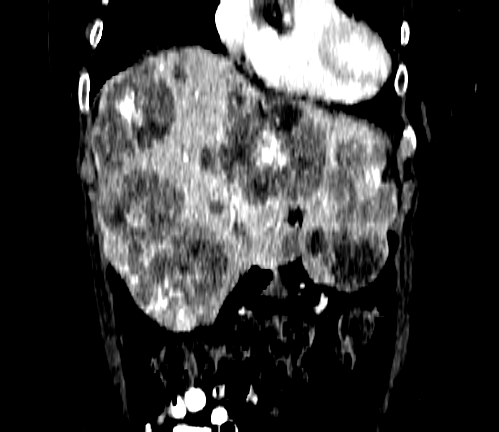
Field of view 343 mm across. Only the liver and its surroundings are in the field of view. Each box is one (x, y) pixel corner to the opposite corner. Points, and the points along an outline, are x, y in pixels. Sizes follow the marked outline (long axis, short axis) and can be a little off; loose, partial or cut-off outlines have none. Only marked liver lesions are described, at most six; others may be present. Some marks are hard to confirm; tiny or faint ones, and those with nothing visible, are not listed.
CT of the liver, coronal reconstruction, narrow liver window (level 110, width 150 HU).
This plane shows six marked areas, which belong to two liver lesions. (1a) Large hypoattenuating part, in the left liver lobe, at (273, 152). (1b) Large hypoattenuating part, in the liver, subcapsular, at (189, 266). (1c) Heterogeneous part, 83 by 51 mm, in the liver, outline 146,61 152,61 156,78 164,79 172,92 168,134 165,139 154,139 150,147 137,147 124,157 121,169 99,169 94,153 86,147 86,135 97,126 105,87 112,79 121,79 133,65 145,65. (1d) 16 by 10 mm oval hypoattenuating part in the liver, outline 175,61 183,61 183,64 185,65 185,78 182,79 182,82 178,82 177,78 173,78 172,65 175,64. (2) Hypoattenuating focal lesion, 11 by 11 mm, in the left lobe, outline 210,201 222,201 222,213 210,213. (1e) Hypoattenuating part, in the left lobe, at (236, 229). Part 1a's attenuation is about 95 HU; the adjacent liver is about 140 HU. Its attenuation is heterogeneous, from about 40 to 155 HU. It may consist of adjoining lesions.